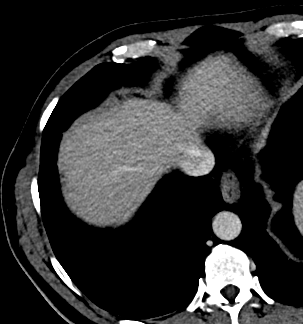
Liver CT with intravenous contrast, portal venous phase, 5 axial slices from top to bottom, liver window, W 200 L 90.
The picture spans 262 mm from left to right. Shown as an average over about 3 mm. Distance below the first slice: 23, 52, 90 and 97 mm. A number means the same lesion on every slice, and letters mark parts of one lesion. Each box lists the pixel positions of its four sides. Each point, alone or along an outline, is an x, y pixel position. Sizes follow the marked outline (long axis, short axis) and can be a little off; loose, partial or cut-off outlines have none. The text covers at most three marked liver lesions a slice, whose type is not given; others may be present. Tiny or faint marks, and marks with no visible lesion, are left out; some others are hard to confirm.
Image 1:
No focal liver lesion is marked on this slice. The liver measures about 95 HU.
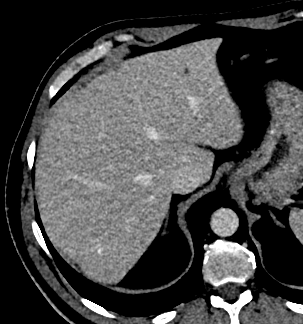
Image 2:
(1) A hypoattenuating focal lesion is seen in the left liver lobe; it measures about 6 mm on this slice. It is too small to characterize. Location on the image: left=184, top=68, right=188, bottom=73.
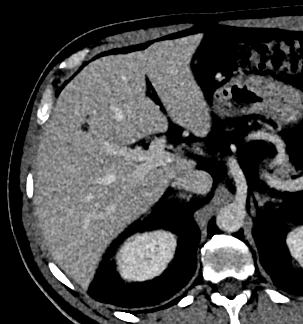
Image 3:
(2) This slice shows a hypoattenuating lesion in the right liver lobe, about 8 mm. At this size it is too small to characterize. Position: left=80, top=123, right=89, bottom=131.
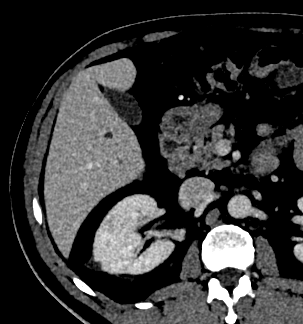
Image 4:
(3) There is a hypoattenuating lesion in the right hepatic lobe, measuring about 8 by 6 mm. It is too small to characterize. Position: left=104, top=132, right=112, bottom=137.
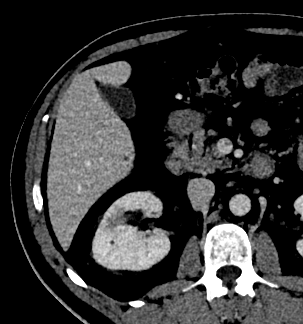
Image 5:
(4) This slice shows a hypoattenuating lesion in the right liver lobe, about 5 mm. At this size it is too small to characterize. Location on the image: left=123, top=156, right=128, bottom=160.
Summary: Four liver lesions are marked in the scan in both lobes.